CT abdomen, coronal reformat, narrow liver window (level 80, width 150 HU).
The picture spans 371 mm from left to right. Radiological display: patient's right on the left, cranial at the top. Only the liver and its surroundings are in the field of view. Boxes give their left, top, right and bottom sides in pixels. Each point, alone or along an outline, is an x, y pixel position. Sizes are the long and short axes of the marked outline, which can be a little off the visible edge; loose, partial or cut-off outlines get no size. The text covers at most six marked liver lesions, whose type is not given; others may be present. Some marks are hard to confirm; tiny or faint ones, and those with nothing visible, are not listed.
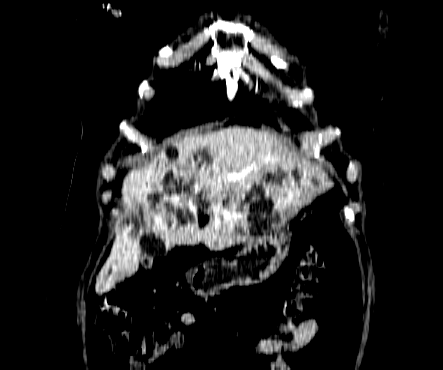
FINDINGS: There are seven marked areas on this plane; they are parts of four liver lesions. (1a) Large hypoattenuating part, in the left liver lobe, at (259, 202). (1b) Hypoattenuating part in the liver, at (181, 200). (1c) Hypoattenuating part, in the liver, at (134, 225). (2) 22 by 18 mm hypoattenuating lesion in the left hepatic lobe, within left=192, top=146, right=212, bottom=169. (3) Hypoattenuating lesion, 14 by 11 mm, in the liver, within left=165, top=146, right=178, bottom=160. (1d) Hypoattenuating part in the left liver lobe, at (287, 212). Part 1a's attenuation is about 50 HU; the adjacent liver is about 110 HU. Its attenuation is heterogeneous, from about 10 to 115 HU. Its outline is notched, as when neighboring lesions touch.
Conclusion: Multiple liver lesions. All are hypoattenuating to the liver.